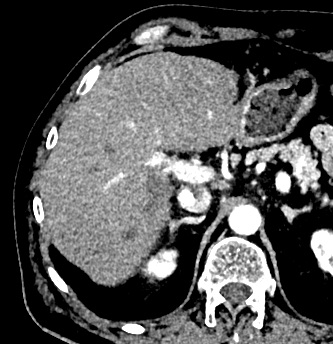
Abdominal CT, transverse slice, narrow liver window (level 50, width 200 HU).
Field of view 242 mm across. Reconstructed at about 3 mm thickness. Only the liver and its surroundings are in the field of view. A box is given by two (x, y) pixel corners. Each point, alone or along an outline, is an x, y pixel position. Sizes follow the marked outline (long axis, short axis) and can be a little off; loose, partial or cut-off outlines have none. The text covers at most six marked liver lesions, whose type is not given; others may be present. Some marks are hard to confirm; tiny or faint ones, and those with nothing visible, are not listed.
FINDINGS: Two marked liver lesions are seen on this slice. (1) Hypoattenuating focal lesion mainly in the right lobe, at (155, 185). This slice passes near its lower end. (2) Hypoattenuating lesion, 11 by 8 mm, in the right hepatic lobe, posteriorly, within (123, 229)-(136, 239). Lesion 1's attenuation is about 45 HU; the adjacent liver is about 65 HU.
Conclusion: Two liver lesions in the right lobe on this slice.